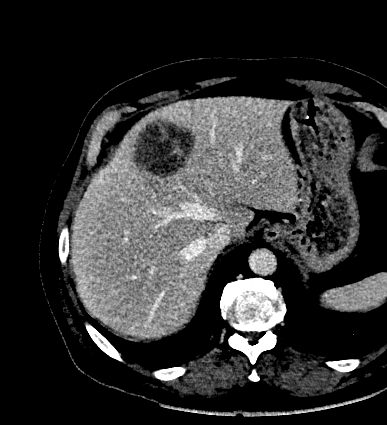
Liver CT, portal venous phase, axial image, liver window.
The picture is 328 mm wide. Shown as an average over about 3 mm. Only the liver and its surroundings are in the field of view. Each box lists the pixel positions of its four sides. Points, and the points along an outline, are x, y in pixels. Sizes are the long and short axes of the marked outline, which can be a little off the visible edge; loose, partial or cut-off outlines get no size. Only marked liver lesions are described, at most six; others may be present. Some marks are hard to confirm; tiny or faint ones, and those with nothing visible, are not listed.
Findings: There is a rounded poorly enhancing, hypoattenuating mass lesion in the liver, measuring about 5.6 x 4.8 cm. Its attenuation is about 45 HU; the adjacent liver is about 110 HU. Its edge follows (155, 119) (160, 119) (186, 128) (194, 136) (194, 143) (192, 150) (183, 165) (175, 172) (164, 176) (150, 173) (138, 166) (133, 159) (133, 144) (138, 133) (147, 123).
Impression: Rounded poorly enhancing, hypoattenuating mass lesion in the liver, 5.6 cm on this slice.